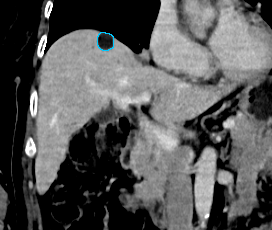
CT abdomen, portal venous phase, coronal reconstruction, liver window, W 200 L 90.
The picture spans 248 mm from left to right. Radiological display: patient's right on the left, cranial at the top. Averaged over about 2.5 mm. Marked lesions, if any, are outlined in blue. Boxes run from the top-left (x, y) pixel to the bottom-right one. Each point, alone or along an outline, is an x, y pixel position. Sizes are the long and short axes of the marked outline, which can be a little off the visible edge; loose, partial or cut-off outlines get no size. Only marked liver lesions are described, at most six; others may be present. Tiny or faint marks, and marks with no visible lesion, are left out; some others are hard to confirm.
On this image: A rounded hypoattenuating lesion is seen in the right hepatic lobe, subcapsular; it measures about 16 by 15 mm on this plane. Its attenuation is about 10 HU; the adjacent liver is about 115 HU. Its margin is well defined.
IMPRESSION: Rounded hypoattenuating lesion in the right hepatic lobe, up to 1.6 cm here.